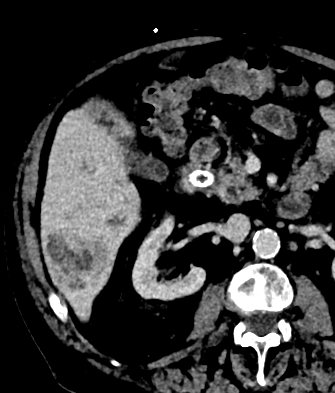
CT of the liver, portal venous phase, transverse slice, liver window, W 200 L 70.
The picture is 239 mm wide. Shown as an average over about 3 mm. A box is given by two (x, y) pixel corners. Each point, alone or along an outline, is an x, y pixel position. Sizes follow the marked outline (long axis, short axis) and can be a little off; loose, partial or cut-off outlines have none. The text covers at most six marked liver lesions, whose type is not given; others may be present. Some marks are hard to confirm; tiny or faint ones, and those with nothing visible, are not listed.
- Findings: There is a hypoattenuating lesion in the right hepatic lobe, measuring about 47 by 41 mm.
- Appearance: It measures about 65 HU against about 105 HU in the liver around it. It enhances only in part, measuring from about 35 to 90 HU.
- Position: (46, 234)-(108, 290).
- Impression: Hypoattenuating lesion in the right hepatic lobe, 4.7 cm on this slice.